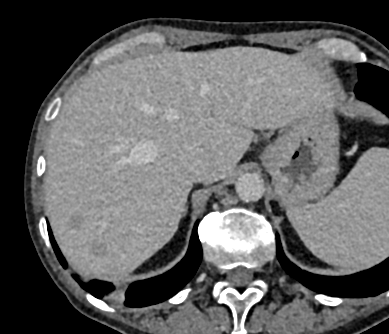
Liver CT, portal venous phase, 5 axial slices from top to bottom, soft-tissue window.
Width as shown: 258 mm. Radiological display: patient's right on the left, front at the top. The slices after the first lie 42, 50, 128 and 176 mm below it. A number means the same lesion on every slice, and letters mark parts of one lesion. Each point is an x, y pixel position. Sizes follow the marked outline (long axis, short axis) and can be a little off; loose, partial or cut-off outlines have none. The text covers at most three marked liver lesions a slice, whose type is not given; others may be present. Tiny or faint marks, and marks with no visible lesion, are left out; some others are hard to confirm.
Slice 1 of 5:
Two focal liver lesions are marked on this slice. (1) 1.2 x 1.1 cm rounded hypoattenuating lesion in the right liver lobe, toward the back, at (98, 248). (2) Rounded hypoattenuating focal lesion, 1.1 x 1.0 cm, in the right liver lobe, toward the back, at (75, 222). Lesion 1 measures about 70 HU against about 95 HU in the liver around it.
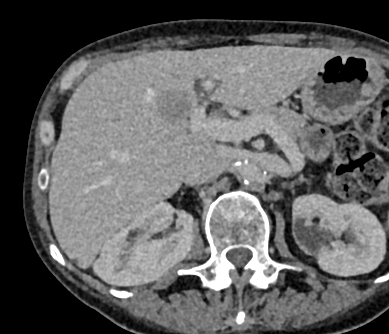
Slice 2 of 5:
(3) A rounded hypoattenuating lesion is seen in the liver; it measures about 2.5 x 2.4 cm on this slice. Its attenuation is about 65 HU; the adjacent liver is about 95 HU.
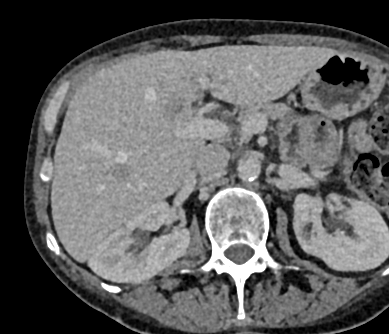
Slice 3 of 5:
Two focal liver lesions are marked on this slice. (3) 1.7 x 1.4 cm rounded hypoattenuating lesion in the liver, at (175, 106). (4) Round hypoattenuating lesion, 1.3 x 1.1 cm, in the right hepatic lobe, at (121, 172). Lesion 3 measures about 70 HU against about 95 HU in the liver around it.
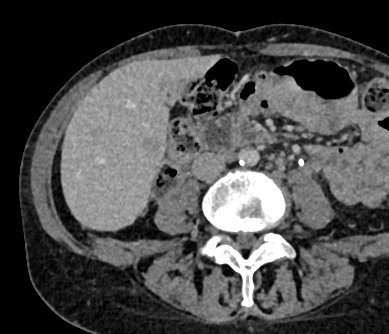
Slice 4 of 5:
(5) Round hypoattenuating lesion in the right hepatic lobe, about 1.3 x 1.1 cm. It is hypoattenuating to the liver parenchyma by about 25 HU (70 versus 95 HU). Location on the image: (151, 144).
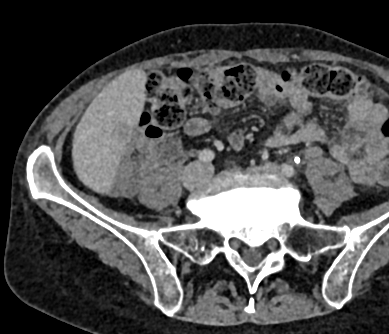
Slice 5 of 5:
(6) This slice shows a rounded hypoattenuating focal lesion in the right lobe, about 1.3 x 1.2 cm. It measures about 70 HU against about 95 HU in the liver around it. It lies at (121, 131).
IMPRESSION: These slices show six marked liver lesions. The largest has a longest axial diameter of 25 mm over all slices, spans 20 mm from top to bottom and holds about 5.8 mL.